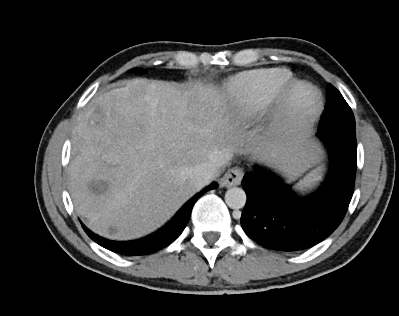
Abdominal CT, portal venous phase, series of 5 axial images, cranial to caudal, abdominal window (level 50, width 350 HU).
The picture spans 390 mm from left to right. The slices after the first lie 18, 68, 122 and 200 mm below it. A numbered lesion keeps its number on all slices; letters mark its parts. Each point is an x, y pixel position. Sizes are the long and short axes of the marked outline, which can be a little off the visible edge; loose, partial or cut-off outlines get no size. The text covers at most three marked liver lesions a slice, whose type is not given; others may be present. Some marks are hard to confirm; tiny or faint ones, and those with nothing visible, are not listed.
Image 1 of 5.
At least two marked liver lesions are seen on this slice. (1) Nearly isoattenuating mass, 132 x 81 mm, mainly in the right lobe, at (113, 141). (2) Hypoattenuating focal lesion, 10 x 9 mm, in the right hepatic lobe, at (112, 230). Lesion 1's attenuation is about 80 HU; the adjacent liver is about 85 HU.
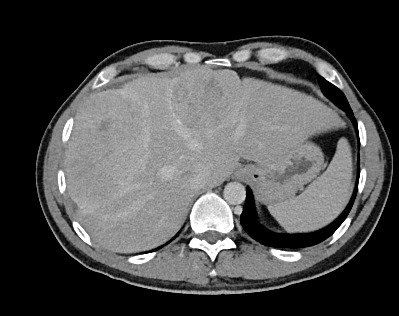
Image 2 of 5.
This slice shows at least two marked liver lesions. (1) Nearly isoattenuating lesion, 118 x 78 mm, mostly in the right hepatic lobe, at (108, 147). (3) 71 x 58 mm mildly hypoattenuating lesion mainly in the left lobe, at (202, 101).
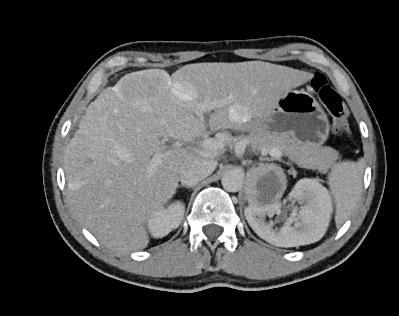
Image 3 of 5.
This slice shows at least three marked liver lesions. (4) Mass in the liver, at (141, 85). (5) Hyperattenuating focal lesion, 20 x 16 mm, in the left hepatic lobe, at (240, 110). (3) Hyperattenuating lesion in the left lobe, at (187, 95). This slice passes near its lower end.
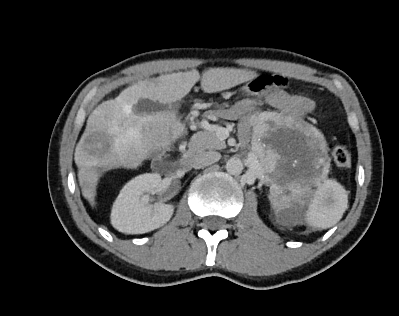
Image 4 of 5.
(6) There is a hypoattenuating, poorly enhancing mass in the right liver lobe, measuring about 34 x 29 mm. It measures about 55 HU against about 90 HU in the liver around it.
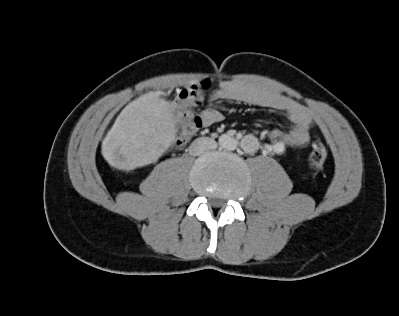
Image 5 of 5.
(7) There is a lesion in the right liver lobe. It is larger on the slices above. It lies at (122, 156).
Summary: These slices show seven marked liver lesions in both lobes.